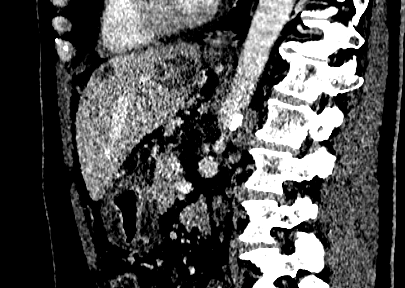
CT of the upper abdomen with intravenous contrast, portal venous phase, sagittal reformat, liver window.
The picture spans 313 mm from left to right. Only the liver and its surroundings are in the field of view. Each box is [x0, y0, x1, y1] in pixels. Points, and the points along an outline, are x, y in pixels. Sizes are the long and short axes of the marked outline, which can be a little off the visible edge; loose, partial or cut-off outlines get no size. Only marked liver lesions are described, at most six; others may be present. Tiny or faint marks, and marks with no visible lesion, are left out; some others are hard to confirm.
Description: This plane shows two marked liver lesions. (1) Rounded hypoattenuating lesion, 34 x 29 mm, mainly in the left lobe, outline 173,53 181,53 185,56 192,58 197,66 197,73 193,82 186,87 180,88 179,90 167,87 155,70 156,63 161,62 164,58. (2) 14 x 10 mm ovoid hypoattenuating focal lesion in the left lobe, outline 106,65 112,66 112,74 106,78 98,77 97,72 101,67. Lesion 1's attenuation is about 50 HU; the adjacent liver is about 85 HU. It is partially enhancing, ranging from about 20 to 95 HU.
Impression: Multiple liver lesions in the left lobe, up to 3.4 cm here.